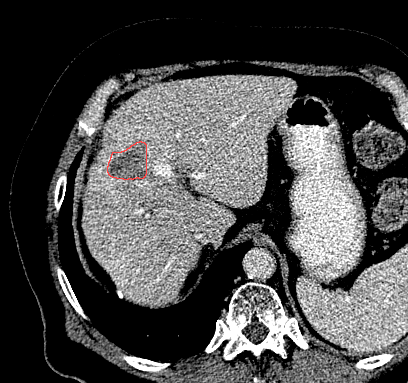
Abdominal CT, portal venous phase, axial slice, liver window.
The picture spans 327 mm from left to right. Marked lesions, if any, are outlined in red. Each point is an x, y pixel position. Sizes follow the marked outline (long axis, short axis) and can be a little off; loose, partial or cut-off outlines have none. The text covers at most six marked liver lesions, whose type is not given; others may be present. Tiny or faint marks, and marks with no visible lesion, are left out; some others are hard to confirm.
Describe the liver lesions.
A hypoattenuating, poorly enhancing mass is seen mainly in the right lobe; it measures about 37 x 26 mm on this slice.
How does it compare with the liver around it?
Its attenuation is about 60 HU; the adjacent liver is about 100 HU.